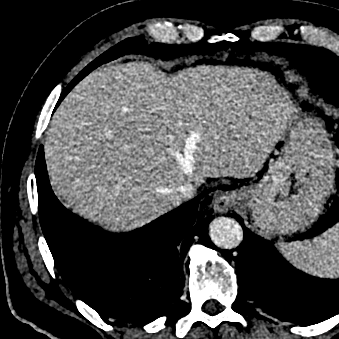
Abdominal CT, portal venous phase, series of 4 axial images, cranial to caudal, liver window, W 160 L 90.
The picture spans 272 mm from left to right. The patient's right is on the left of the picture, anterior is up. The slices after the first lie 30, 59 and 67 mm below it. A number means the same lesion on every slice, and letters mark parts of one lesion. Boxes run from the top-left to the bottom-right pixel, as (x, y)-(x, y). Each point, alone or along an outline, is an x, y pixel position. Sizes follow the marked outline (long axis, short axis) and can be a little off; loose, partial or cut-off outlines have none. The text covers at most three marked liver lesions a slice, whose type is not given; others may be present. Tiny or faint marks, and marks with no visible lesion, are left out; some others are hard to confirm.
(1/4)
No focal liver lesion is marked on this slice. Liver attenuation is about 100 HU.
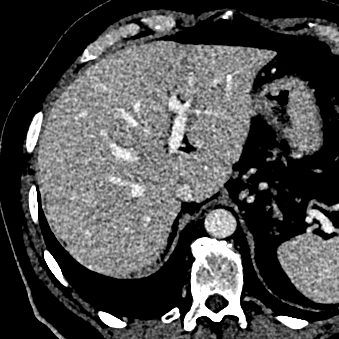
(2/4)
No marked lesion here. The liver measures about 100 HU.
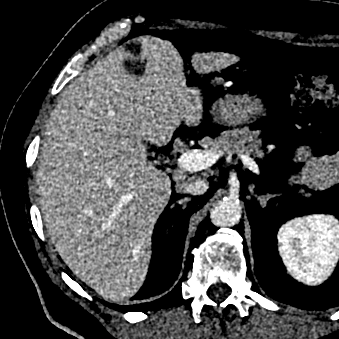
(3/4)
This slice shows two marked areas that join into one lesion outside it. (1a) Oval hypoattenuating part, 19 x 12 mm, in the liver, within (123, 58)-(145, 74). (1b) Hypoattenuating part, 15 x 11 mm, in the liver, within (125, 42)-(142, 55). Part 1a is hypoattenuating to the liver parenchyma by about 70 HU (30 versus 100 HU). Its margin is well defined.
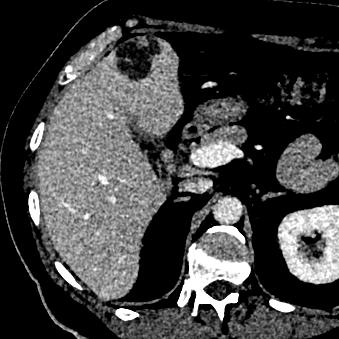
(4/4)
(1) A hypoattenuating lesion is seen in the liver; it measures about 42 x 33 mm on this slice. Its attenuation is about 20 HU; the adjacent liver is about 100 HU. Position: (115, 36)-(159, 79).
IMPRESSION: Marked liver lesions; areas that are separate on one slice join above or below it.